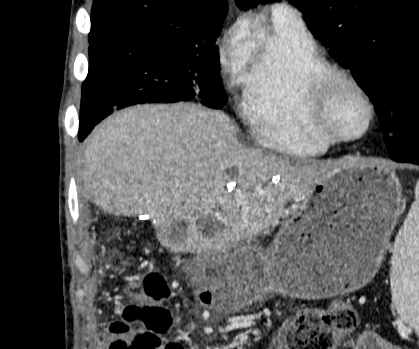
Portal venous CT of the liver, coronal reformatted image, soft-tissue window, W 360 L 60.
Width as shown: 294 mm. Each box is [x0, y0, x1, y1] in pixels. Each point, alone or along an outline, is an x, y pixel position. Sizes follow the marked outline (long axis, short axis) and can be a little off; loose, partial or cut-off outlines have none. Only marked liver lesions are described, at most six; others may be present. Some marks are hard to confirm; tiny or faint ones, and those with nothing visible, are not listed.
Findings: This plane shows three marked liver lesions. (1) 21 x 18 mm hypoattenuating, poorly enhancing focal lesion in the liver, within [195, 214, 224, 239]. (2) 19 x 16 mm rounded poorly enhancing, hypoattenuating lesion in the liver, within [167, 220, 189, 243]. (3) Hypoattenuating focal lesion, 8 mm, in the left liver lobe, within [227, 167, 237, 176]. Lesion 1 is hypoattenuating to the liver parenchyma by about 60 HU (35 versus 95 HU).
Impression: Three liver lesions, the largest 2.1 cm on this plane. All are hypoattenuating to the liver.